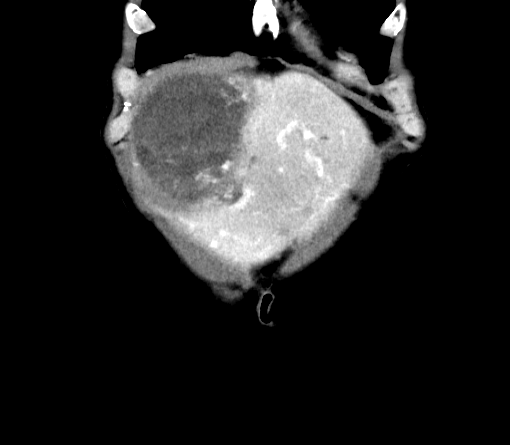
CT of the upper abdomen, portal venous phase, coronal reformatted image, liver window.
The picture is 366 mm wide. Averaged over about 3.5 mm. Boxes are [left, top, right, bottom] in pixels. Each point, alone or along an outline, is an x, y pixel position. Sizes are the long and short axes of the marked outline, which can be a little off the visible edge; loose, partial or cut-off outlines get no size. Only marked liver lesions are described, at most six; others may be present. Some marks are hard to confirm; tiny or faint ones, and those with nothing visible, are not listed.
FINDINGS: A large hypoattenuating lesion is seen in the liver. It is hypoattenuating to the liver parenchyma by about 40 HU (50 versus 90 HU). It may consist of adjoining lesions. It lies at (191, 133).
Impression: Large hypoattenuating lesion in the liver.